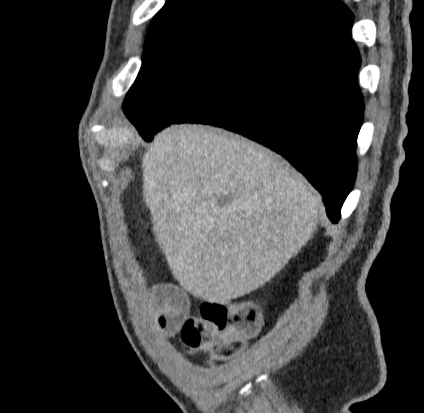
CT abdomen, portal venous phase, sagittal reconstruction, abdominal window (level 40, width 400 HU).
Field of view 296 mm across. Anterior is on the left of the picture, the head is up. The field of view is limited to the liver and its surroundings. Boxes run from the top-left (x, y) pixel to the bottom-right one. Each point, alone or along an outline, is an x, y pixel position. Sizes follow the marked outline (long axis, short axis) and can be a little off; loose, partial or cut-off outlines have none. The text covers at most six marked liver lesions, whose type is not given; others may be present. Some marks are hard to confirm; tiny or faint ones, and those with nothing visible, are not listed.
On this image: A hypoattenuating focal lesion is seen in the right lobe; it measures about 13 x 9 mm on this plane. It is hypoattenuating to the liver parenchyma by about 55 HU (35 versus 90 HU). Its margin is well defined. Location on the image: (217, 194) to (233, 207).
Impression: Hypoattenuating focal lesion, 1.3 cm, in the right lobe.